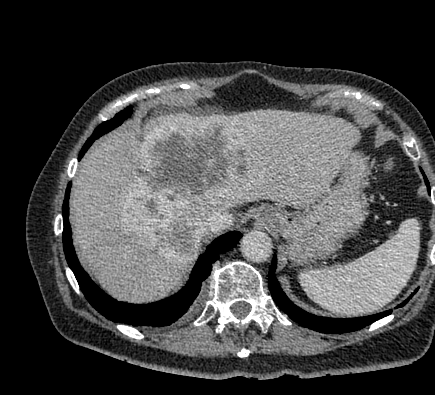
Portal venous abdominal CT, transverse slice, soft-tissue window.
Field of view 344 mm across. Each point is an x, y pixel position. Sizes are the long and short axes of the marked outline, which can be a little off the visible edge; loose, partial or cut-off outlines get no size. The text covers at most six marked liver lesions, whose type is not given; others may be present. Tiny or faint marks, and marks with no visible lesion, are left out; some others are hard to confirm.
Lesion with heterogeneous contrast enhancement in the liver, about 115 by 84 mm overall. It is partially enhancing, ranging from about 15 to 135 HU. It may consist of adjoining lesions.